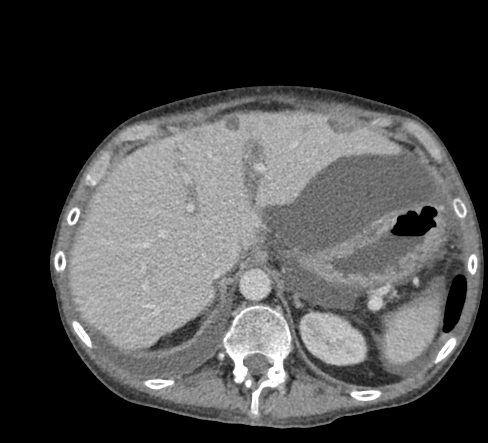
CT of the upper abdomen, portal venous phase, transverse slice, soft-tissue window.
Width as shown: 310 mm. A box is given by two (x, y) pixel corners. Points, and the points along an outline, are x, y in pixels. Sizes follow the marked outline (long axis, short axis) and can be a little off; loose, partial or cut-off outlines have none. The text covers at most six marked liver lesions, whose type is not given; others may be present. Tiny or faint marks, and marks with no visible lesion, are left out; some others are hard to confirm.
Description: This slice shows three marked areas, which belong to two liver lesions. (1a) Rounded hypoattenuating part, in the left lobe, abutting the liver capsule, at (232, 123). This slice passes near its upper end. (2) 1.4 x 0.8 cm ovoid poorly enhancing, hypoattenuating lesion in the left lobe, within (328, 119)-(348, 131). (1b) Hypoattenuating part in the left liver lobe, at (196, 134). It is larger on the slices below. Part 1a is hypoattenuating to the liver parenchyma by about 75 HU (30 versus 105 HU). It is well defined.
IMPRESSION: Multiple liver lesions in the left lobe, up to 1.4 cm here. All are hypoattenuating to the liver.